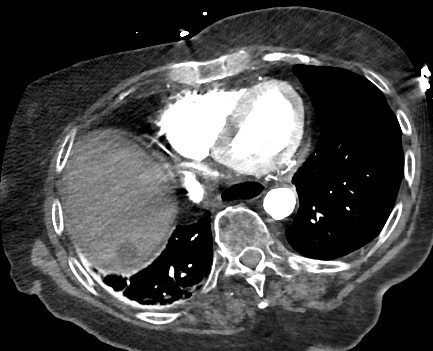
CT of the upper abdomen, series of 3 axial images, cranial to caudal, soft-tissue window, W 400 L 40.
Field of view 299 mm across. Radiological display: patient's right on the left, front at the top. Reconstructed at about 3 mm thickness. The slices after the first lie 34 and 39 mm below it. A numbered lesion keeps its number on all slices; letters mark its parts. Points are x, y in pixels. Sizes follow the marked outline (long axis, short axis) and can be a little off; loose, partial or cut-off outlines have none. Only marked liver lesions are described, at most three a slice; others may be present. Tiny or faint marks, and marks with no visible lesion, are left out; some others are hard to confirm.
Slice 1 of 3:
(1) A hypoattenuating focal lesion is seen in the right lobe, posteriorly. Its attenuation is about 15 HU; the adjacent liver is about 55 HU. Location on the image: (127, 253).
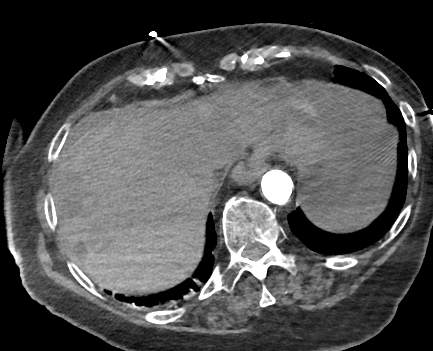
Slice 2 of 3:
Two marked liver lesions are seen on this slice. (2) Faintly hypoattenuating lesion in the right lobe, at (67, 191). (3) Hypoattenuating lesion in the right hepatic lobe, posteriorly, at (80, 249). Lesion 2's attenuation is about 50 HU; the adjacent liver is about 65 HU.
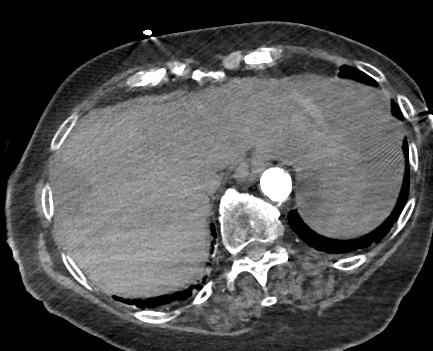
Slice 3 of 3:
(2) Hypoattenuating lesion in the right liver lobe. It measures about 40 HU against about 60 HU in the liver around it. Location on the image: (69, 187).
Impression: The scan holds three marked liver lesions in the right lobe.